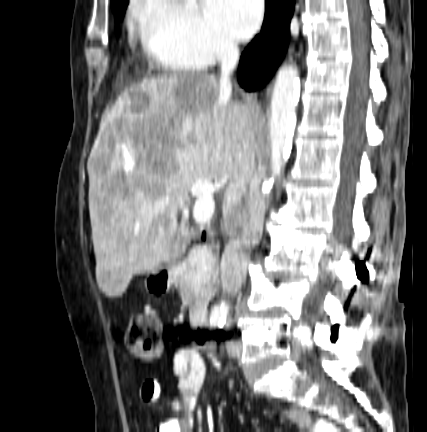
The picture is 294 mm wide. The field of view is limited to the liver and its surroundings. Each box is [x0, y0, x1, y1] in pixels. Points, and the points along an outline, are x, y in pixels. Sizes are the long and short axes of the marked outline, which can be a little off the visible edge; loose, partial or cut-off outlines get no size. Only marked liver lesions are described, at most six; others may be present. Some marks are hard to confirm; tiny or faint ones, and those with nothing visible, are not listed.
CT abdomen, sagittal reconstruction, soft-tissue window.
One marked liver lesion appears as at least three separate parts on this plane. (1a) Large lobulated hypoattenuating part, in the left lobe, at (135, 155). (1b) Hypoattenuating part, in the left liver lobe, at (162, 220). (1c) Hypoattenuating part, in the liver, at (234, 219). Part 1a is hypoattenuating to the liver parenchyma by about 40 HU (95 versus 135 HU). It is heterogeneous, ranging from about 65 to 150 HU. Its outline is notched, as when neighboring lesions touch.